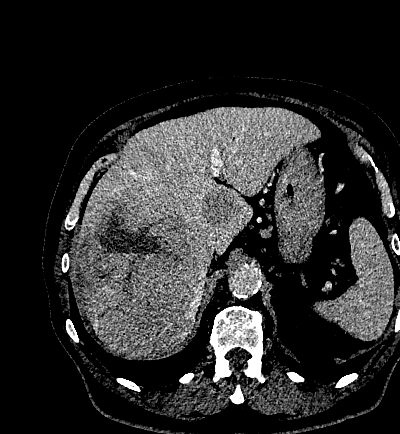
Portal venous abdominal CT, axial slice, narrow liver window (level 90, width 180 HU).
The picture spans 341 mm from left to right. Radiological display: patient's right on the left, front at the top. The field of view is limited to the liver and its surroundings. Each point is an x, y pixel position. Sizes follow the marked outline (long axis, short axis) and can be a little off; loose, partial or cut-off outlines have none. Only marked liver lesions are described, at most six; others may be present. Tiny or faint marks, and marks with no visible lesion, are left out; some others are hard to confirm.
FINDINGS: This slice shows two marked liver lesions. (1) 13.8 x 10.1 cm ovoid slightly hypoattenuating lesion mainly in the right lobe, at (140, 274). (2) 3.2 x 3.1 cm rounded hypoattenuating mass lesion mainly in the left lobe, at (219, 207). Lesion 1's attenuation is about 75 HU; the adjacent liver is about 90 HU. It is partially enhancing, ranging from about 25 to 100 HU.
Conclusion: Multiple liver lesions in both lobes, up to 13.8 cm here.